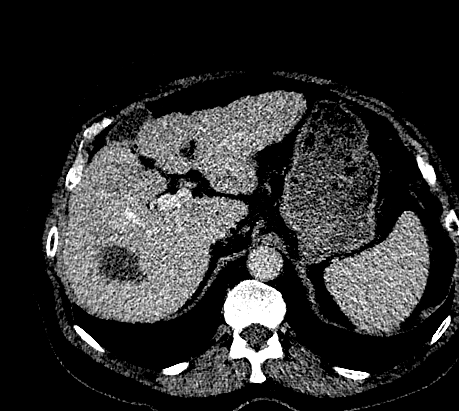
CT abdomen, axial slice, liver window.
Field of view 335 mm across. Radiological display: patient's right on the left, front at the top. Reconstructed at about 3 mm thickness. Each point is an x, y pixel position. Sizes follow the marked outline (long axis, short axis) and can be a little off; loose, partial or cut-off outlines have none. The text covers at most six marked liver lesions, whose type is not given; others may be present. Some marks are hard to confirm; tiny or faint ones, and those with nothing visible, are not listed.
Findings: Oval hypoattenuating lesion in the right hepatic lobe, toward the back, about 3.9 x 2.7 cm. It is hypoattenuating to the liver parenchyma by about 50 HU (30 versus 80 HU).
IMPRESSION: Oval hypoattenuating lesion in the right hepatic lobe, 3.9 cm on this slice.